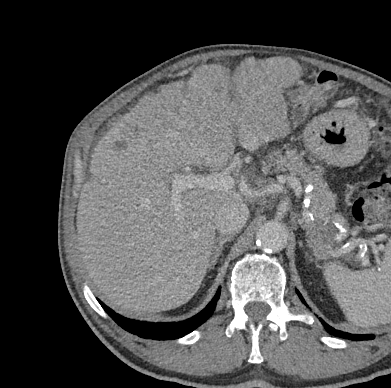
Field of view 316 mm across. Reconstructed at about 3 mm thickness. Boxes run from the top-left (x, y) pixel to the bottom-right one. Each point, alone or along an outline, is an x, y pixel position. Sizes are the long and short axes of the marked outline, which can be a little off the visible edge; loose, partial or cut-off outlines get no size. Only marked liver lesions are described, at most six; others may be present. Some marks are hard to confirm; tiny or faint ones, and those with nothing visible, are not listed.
CT of the liver with intravenous contrast, portal venous phase, transverse slice, soft-tissue window.
- Findings: This slice shows a hypoattenuating lesion in the right liver lobe.
- Position: (130, 132).
- Impression: Hypoattenuating lesion in the right liver lobe.